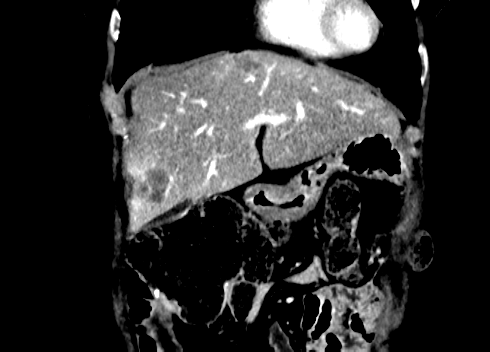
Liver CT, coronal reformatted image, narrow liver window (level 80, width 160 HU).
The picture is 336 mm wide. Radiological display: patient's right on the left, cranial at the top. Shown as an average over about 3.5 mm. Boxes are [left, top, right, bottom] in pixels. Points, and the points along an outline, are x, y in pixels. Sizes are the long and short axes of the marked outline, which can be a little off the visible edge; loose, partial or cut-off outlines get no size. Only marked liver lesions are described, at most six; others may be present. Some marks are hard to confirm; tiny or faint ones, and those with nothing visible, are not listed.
{"findings": "Two focal liver lesions are marked on this plane. (1) Hypoattenuating lesion, 25 x 20 mm, in the right lobe, within [136, 169, 168, 202]. (2) Hypoattenuating focal lesion, in the left lobe, at (246, 63).", "appearance": "Lesion 1's attenuation is about 70 HU; the adjacent liver is about 105 HU.", "impression": "Two liver lesions in both lobes on this plane."}